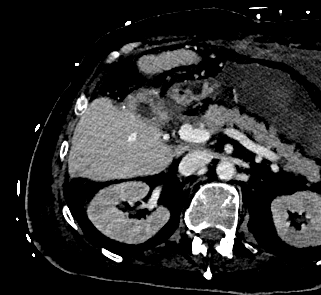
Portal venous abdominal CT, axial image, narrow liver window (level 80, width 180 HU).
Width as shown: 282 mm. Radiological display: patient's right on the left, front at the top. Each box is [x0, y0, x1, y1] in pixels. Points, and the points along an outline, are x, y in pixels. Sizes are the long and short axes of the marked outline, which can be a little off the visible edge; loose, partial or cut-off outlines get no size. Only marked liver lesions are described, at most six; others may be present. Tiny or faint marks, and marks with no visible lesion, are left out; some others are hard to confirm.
No marked lesion here.